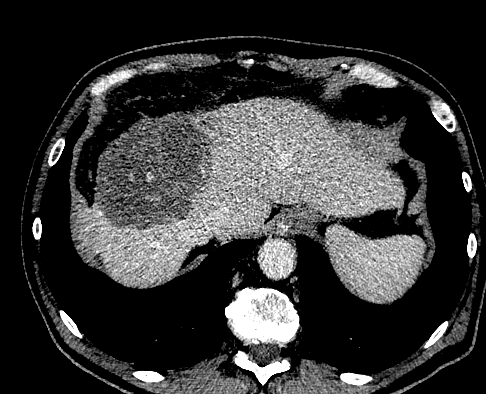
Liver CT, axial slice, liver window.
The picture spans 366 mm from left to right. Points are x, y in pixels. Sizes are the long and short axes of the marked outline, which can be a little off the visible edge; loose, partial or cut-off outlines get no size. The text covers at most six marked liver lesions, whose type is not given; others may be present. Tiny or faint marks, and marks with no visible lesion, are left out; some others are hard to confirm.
Description: Two marked liver lesions are seen on this slice. (1) 9.9 x 7.7 cm hypoattenuating mass lesion mostly in the right hepatic lobe, subcapsular, at (148, 177). (2) Hypoattenuating lesion in the right hepatic lobe, at (96, 258). Lesion 1's attenuation is about 35 HU; the adjacent liver is about 80 HU.
Conclusion: Multiple liver lesions in the right lobe, up to 9.9 cm here.